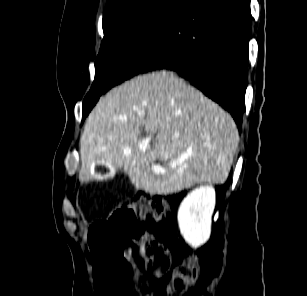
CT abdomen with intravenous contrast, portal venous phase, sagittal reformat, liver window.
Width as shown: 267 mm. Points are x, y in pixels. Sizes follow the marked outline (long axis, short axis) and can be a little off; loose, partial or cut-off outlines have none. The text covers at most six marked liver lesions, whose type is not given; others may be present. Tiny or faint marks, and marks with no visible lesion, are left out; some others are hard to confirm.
Hypoattenuating, poorly enhancing focal lesion in the right lobe, toward the front. Its attenuation is about 45 HU; the adjacent liver is about 115 HU. It is well circumscribed. Location on the image: (102, 170).